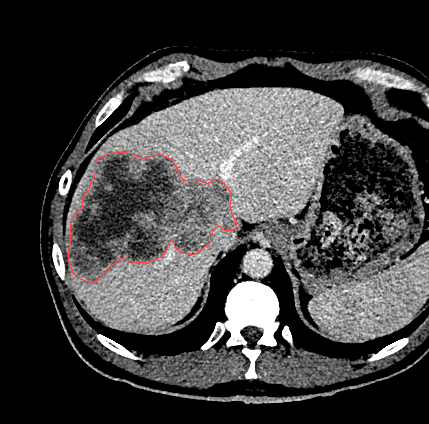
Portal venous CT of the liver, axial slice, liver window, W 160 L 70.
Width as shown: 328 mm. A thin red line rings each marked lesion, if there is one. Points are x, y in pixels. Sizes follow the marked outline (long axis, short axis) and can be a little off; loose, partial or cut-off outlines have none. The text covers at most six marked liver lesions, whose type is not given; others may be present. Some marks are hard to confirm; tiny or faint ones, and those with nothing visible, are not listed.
On this image: There is a lobulated hypoattenuating mass mostly in the right hepatic lobe, measuring about 13.4 x 8.8 cm overall. It is hypoattenuating to the liver parenchyma by about 50 HU (40 versus 90 HU). It enhances only in part, measuring from about 10 to 80 HU. Its outline is notched, as when neighboring lesions touch.
Conclusion: Lobulated hypoattenuating mass mostly in the right hepatic lobe, up to 13.4 cm here.